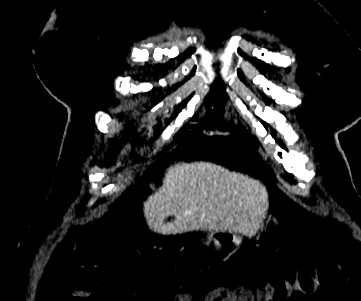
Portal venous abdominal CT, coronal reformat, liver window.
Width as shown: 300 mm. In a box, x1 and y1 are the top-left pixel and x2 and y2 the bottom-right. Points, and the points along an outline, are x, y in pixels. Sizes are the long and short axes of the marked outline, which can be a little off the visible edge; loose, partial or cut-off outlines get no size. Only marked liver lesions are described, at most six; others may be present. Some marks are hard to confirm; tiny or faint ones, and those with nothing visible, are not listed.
On this image: An ovoid hypoattenuating lesion is seen in the left liver lobe; it measures about 10 by 6 mm on this plane. Its bounding box is x1=164 y1=216 x2=175 y2=222.
Impression: Ovoid hypoattenuating lesion in the left liver lobe, 1.0 cm on this plane.